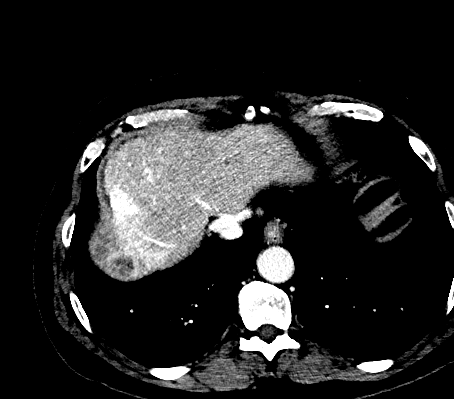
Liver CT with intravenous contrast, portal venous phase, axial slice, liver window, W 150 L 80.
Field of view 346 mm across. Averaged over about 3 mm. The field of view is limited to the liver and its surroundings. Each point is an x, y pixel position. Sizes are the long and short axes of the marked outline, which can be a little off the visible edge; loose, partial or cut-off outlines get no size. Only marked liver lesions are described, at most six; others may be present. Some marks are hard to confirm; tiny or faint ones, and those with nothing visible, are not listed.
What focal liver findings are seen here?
This slice shows a lobulated hypoattenuating lesion in the right liver lobe, toward the back, subcapsular.
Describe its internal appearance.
It is hypoattenuating to the liver parenchyma by about 40 HU (70 versus 110 HU). It enhances unevenly, from about 50 to 115 HU. It could be a cluster of lesions or two adjacent lesions that have merged.
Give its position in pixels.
It lies at (122, 266).